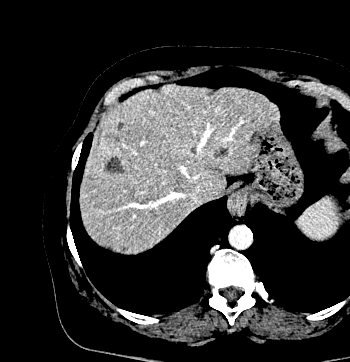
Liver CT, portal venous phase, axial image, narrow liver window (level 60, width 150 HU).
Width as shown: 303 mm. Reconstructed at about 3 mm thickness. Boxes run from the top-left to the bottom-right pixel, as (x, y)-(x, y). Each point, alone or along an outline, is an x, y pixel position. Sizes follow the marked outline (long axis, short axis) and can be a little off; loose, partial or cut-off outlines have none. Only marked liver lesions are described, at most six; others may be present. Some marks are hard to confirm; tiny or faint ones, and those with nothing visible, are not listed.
FINDINGS: Four focal liver lesions are marked on this slice. (1) Round hypoattenuating, poorly enhancing focal lesion, 1.7 x 1.5 cm, in the right liver lobe, outline (112, 157) (115, 157) (119, 160) (122, 167) (121, 172) (111, 173) (106, 171) (105, 169) (106, 161). (2) 1.2 x 0.7 cm ovoid hypoattenuating lesion in the left hepatic lobe, outline (221, 149) (226, 149) (227, 153) (223, 156) (215, 156) (215, 153). (3) Hypoattenuating lesion, in the left hepatic lobe, at (210, 94). (4) Hypoattenuating focal lesion in the right lobe, toward the front, at (120, 125). Lesion 1 measures about 35 HU against about 90 HU in the liver around it.
Impression: Four liver lesions in both lobes, the largest 1.7 cm on this slice. All are hypoattenuating to the liver.